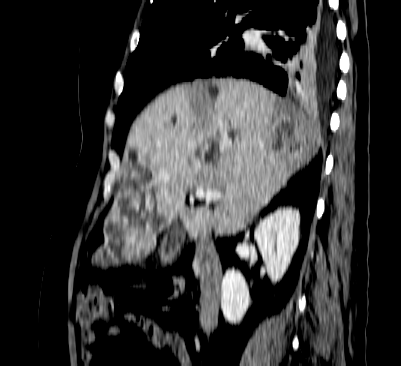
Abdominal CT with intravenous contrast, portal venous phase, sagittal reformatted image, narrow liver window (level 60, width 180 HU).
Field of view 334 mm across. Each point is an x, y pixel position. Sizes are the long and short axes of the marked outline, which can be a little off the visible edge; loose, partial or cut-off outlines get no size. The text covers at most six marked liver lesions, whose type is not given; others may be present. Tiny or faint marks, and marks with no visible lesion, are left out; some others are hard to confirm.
Findings: This plane shows six marked liver lesions. (1) Large hypoattenuating lesion, in the liver, abutting the liver capsule, at (137, 207). (2) Faintly hypoattenuating lesion in the right hepatic lobe, toward the back, at (297, 145). (3) 24 x 21 mm hypoattenuating focal lesion in the liver, at (209, 152). (4) Hypoattenuating lesion, 13 x 8 mm, in the liver, at (213, 91). (5) 6 mm hypoattenuating lesion in the liver, at (173, 119). (6) Hypoattenuating lesion, in the liver, at (231, 134). This plane passes near its edge. At this size, lesion 5 is too small to characterize. Lesion 1 is hypoattenuating to the liver parenchyma by about 40 HU (45 versus 85 HU). It is partially enhancing, ranging from about 20 to 80 HU. Its outline is notched, as when neighboring lesions touch.
IMPRESSION: Multiple liver lesions. All are hypoattenuating to the liver.